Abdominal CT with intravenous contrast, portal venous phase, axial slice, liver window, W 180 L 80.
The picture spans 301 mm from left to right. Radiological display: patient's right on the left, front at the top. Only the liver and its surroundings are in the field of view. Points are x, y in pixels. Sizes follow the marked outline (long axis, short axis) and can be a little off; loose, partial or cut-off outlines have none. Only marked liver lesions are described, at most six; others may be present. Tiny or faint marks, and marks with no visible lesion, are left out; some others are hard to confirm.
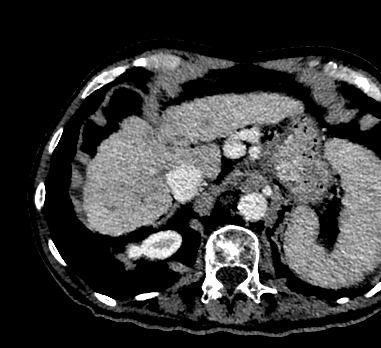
Hypoattenuating lesion in the liver. This slice passes near its upper end. Position: (168, 145).